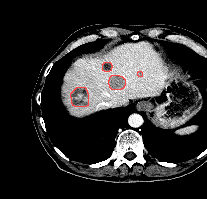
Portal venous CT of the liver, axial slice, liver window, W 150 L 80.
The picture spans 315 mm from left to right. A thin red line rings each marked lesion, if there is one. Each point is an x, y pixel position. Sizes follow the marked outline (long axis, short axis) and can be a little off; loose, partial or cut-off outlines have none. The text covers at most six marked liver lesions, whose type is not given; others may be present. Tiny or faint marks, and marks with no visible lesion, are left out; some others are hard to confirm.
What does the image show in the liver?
Four focal liver lesions are marked on this slice. (1) 30 x 29 mm rounded hypoattenuating lesion mostly in the right hepatic lobe, at (79, 97). (2) 24 x 20 mm hypoattenuating lesion mostly in the left hepatic lobe, at (116, 82). (3) Poorly enhancing, hypoattenuating lesion, 14 x 13 mm, in the left hepatic lobe, at (107, 66). (4) 6 mm hypoattenuating lesion in the left liver lobe, at (140, 74). Lesion 4 is too small to characterize.
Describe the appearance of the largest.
Lesion 1's attenuation is about 70 HU; the adjacent liver is about 110 HU.